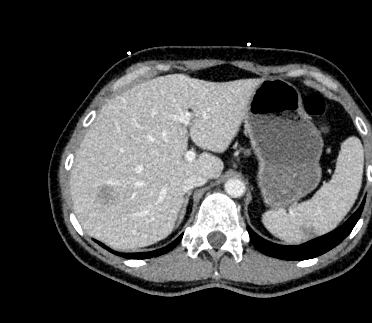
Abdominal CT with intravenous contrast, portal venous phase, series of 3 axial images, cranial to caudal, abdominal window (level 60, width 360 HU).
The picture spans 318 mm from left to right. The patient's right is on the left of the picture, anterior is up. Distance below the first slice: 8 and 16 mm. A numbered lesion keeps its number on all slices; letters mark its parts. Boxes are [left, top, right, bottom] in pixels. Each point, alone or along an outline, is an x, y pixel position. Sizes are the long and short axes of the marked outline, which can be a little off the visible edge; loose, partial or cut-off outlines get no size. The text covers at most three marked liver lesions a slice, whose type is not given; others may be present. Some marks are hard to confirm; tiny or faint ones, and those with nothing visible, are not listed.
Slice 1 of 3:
(1) Hypoattenuating lesion in the right liver lobe, about 1.9 x 1.8 cm. It measures about 90 HU against about 135 HU in the liver around it. Its bounding box is [95, 185, 116, 205].
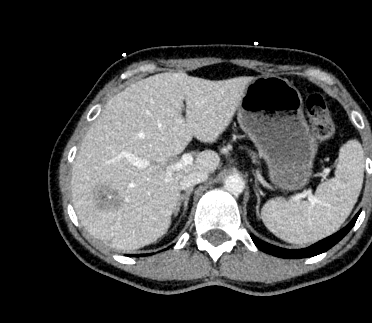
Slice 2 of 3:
(1) A hypoattenuating lesion is seen in the right liver lobe; it measures about 2.9 x 2.3 cm on this slice. It measures about 90 HU against about 135 HU in the liver around it. Location on the image: [91, 183, 122, 210].
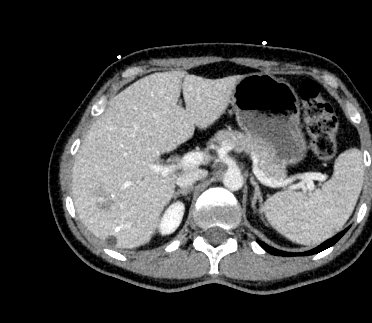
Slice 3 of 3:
Two marked liver lesions are seen on this slice. (1) Hypoattenuating focal lesion, 2.2 x 1.6 cm, in the right lobe, within [93, 187, 115, 210]. (2) Round hypoattenuating focal lesion, 1.1 x 1.0 cm, in the right lobe, toward the back, within [105, 236, 116, 248]. Lesion 1's attenuation is about 105 HU; the adjacent liver is about 140 HU.
Summary: Two marked liver lesions are seen on these slices in the right lobe. The largest spans 28 mm transverse, 25 mm anteroposterior and 25 mm craniocaudal, volume about 8.1 mL.